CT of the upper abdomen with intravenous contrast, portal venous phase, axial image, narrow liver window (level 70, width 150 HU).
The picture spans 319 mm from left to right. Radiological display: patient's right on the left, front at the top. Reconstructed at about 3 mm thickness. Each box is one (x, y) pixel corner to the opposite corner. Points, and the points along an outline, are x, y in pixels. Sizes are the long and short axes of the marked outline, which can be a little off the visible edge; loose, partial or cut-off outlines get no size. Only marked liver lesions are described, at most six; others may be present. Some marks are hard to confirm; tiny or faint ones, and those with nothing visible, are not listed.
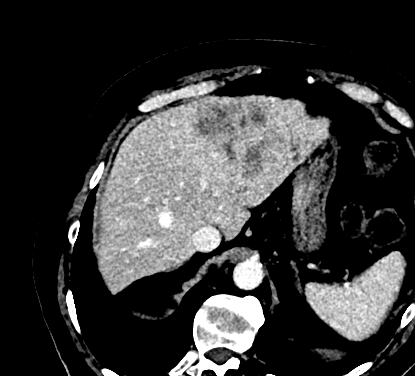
FINDINGS: This slice shows two marked areas that join into one lesion outside it. (1a) Hypoattenuating part in the left liver lobe, at (235, 121). (1b) Lobulated hypoattenuating part, in the left liver lobe, at (253, 157). Part 1a measures about 75 HU against about 100 HU in the liver around it.